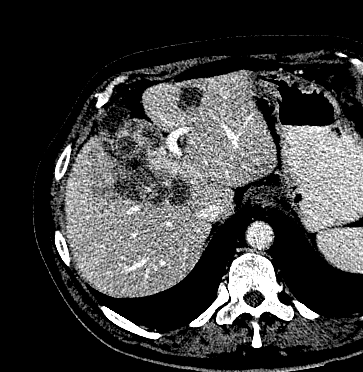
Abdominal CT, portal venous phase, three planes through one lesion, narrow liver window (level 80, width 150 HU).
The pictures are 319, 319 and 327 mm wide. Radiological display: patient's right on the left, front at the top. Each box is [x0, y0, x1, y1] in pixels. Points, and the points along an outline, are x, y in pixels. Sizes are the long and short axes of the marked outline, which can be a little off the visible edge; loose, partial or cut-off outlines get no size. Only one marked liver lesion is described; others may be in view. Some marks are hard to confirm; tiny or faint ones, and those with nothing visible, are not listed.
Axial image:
Rounded hypoattenuating lesion mainly in the left lobe, about 25 by 22 mm. It measures about 25 HU against about 95 HU in the liver around it. Its bounding box is [177, 85, 202, 109].
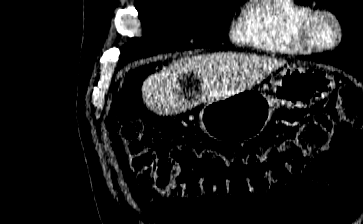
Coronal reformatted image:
28 by 24 mm. Location on the image: [176, 72, 201, 102].
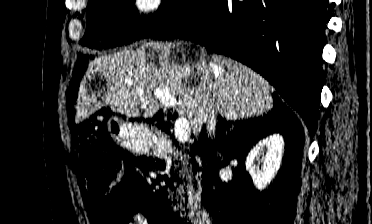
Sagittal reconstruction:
28 by 20 mm. Position: [85, 72, 108, 102].
Impression: The lesion is 2.4 x 2.2 x 2.7 cm in extent (transverse x anteroposterior x craniocaudal), about 6.5 mL.